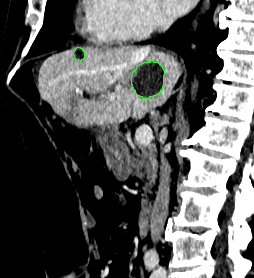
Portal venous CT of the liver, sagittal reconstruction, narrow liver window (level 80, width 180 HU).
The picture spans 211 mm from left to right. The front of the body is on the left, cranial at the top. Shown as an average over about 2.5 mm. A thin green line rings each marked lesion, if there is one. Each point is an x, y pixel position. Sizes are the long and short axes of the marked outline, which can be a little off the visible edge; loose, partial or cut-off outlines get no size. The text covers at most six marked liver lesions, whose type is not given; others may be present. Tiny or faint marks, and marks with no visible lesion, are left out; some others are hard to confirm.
On this image: This plane shows two marked liver lesions. (1) Round hypoattenuating lesion, 31 x 26 mm, in the liver, at (147, 80). (2) 10 x 8 mm hypoattenuating focal lesion in the left lobe, at (79, 54). Lesion 1 measures about 15 HU against about 105 HU in the liver around it. Its margin is well defined.
Summary: Multiple liver lesions, up to 3.1 cm here.